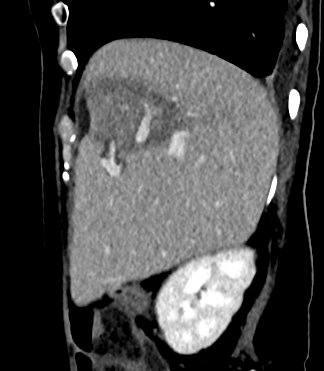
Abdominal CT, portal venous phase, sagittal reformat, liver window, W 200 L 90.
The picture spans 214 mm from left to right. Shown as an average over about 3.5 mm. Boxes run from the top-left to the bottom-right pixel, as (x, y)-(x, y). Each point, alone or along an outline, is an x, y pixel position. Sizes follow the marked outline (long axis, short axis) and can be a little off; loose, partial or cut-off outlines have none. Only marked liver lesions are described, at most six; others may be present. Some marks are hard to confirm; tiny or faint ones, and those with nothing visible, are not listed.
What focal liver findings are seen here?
This plane shows a hypoattenuating lesion in the right liver lobe, about 71 by 50 mm.
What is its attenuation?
It is hypoattenuating to the liver parenchyma by about 25 HU (75 versus 100 HU). It shows heterogeneous contrast enhancement, from about 60 to 110 HU.
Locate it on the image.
Its outline runs through (113, 74) (139, 77) (150, 83) (159, 92) (176, 103) (186, 118) (185, 125) (174, 129) (167, 143) (162, 146) (146, 146) (139, 140) (128, 149) (118, 149) (111, 144) (104, 146) (94, 140) (90, 134) (92, 117) (85, 88) (98, 77) (112, 76).